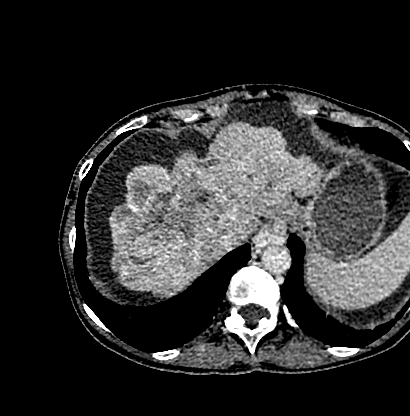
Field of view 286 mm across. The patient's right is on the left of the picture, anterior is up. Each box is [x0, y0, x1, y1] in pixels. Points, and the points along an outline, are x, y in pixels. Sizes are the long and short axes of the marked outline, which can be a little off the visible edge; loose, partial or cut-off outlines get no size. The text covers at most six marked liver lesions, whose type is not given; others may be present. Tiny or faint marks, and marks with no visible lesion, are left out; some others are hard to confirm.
CT of the upper abdomen, portal venous phase, transverse slice, liver window, W 200 L 80.
- Findings: This slice shows a large slightly hypoattenuating mass lesion mostly in the right hepatic lobe.
- Appearance: It measures about 85 HU against about 100 HU in the liver around it. It shows heterogeneous contrast enhancement, from about 45 to 120 HU.
- Position: (161, 209).
- Impression: Large slightly hypoattenuating mass lesion mostly in the right hepatic lobe.